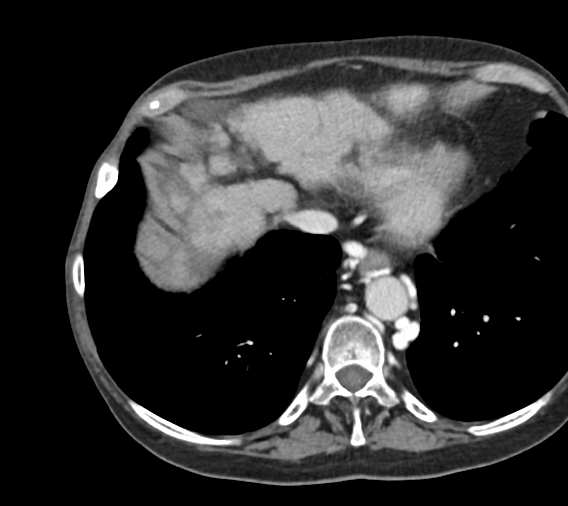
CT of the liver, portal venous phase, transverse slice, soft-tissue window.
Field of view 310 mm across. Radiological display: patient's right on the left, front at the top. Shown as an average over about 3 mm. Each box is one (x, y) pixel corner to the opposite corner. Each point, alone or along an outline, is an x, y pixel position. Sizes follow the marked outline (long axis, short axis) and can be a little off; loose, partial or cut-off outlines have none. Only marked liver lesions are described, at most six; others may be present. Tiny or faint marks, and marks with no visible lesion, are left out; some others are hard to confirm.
Findings: A hypoattenuating lesion is seen in the right lobe, abutting the liver capsule. It is larger on the slices below. It is hypoattenuating to the liver parenchyma by about 75 HU (40 versus 115 HU). It enhances only in part, measuring from about 20 to 75 HU. Location on the image: (196, 260).
Summary: Hypoattenuating lesion in the right lobe.